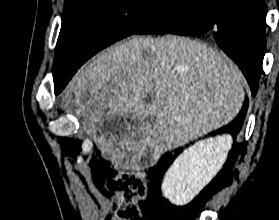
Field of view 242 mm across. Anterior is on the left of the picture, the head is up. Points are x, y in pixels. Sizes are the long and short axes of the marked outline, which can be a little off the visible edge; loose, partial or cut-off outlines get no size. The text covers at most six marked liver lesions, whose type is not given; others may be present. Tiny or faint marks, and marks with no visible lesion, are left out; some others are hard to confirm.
Abdominal CT, sagittal reformatted image, narrow liver window (level 70, width 200 HU).
{"findings": "Three marked liver lesions are seen on this plane. (1) Large hypoattenuating lesion, in the right hepatic lobe, at (126, 134). (2) Ovoid hypoattenuating lesion, 14 by 10 mm, in the right liver lobe, at (147, 54). (3) Hypoattenuating lesion, 11 by 9 mm, in the right lobe, at (149, 97).", "appearance": "Lesion 1 measures about 60 HU against about 80 HU in the liver around it. Its outline is notched, as when neighboring lesions touch.", "impression": "Multiple liver lesions in the right lobe. All are hypoattenuating to the liver."}